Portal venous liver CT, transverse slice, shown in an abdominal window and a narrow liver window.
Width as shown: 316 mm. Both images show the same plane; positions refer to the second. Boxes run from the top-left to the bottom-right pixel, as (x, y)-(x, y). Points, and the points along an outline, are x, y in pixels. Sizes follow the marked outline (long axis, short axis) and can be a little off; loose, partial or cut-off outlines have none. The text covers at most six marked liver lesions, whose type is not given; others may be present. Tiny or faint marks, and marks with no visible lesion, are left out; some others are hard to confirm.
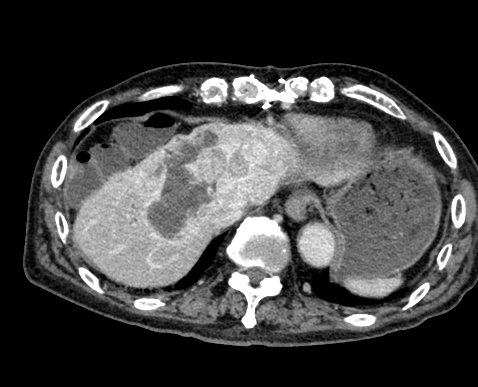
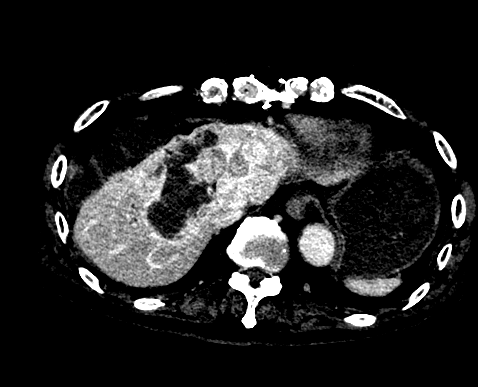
A large heterogeneously enhancing mass lesion is seen in the liver. It enhances only in part, measuring from about 25 to 175 HU. It may consist of adjoining lesions. Position: (193, 168).